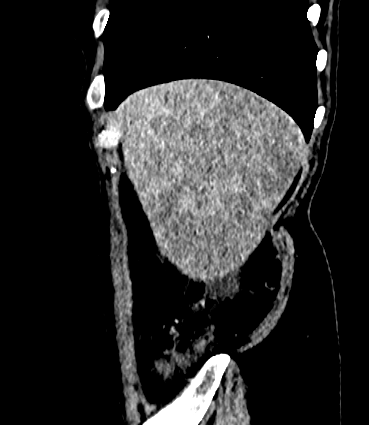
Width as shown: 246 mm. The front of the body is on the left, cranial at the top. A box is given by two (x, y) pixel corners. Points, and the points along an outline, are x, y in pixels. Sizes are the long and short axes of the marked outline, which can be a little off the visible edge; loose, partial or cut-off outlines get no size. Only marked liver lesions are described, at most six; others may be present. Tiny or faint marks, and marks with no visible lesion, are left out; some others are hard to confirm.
CT of the liver, sagittal reconstruction, narrow liver window (level 40, width 150 HU).
Description: This plane shows at least two marked areas that join into one lesion outside it. (1a) Hypoattenuating part in the right hepatic lobe, posteriorly, at (282, 161). (1b) Mildly hypoattenuating part, in the right lobe, at (160, 166). Part 1a is hypoattenuating to the liver parenchyma by about 20 HU (30 versus 50 HU). Its outline is notched, as when neighboring lesions touch.